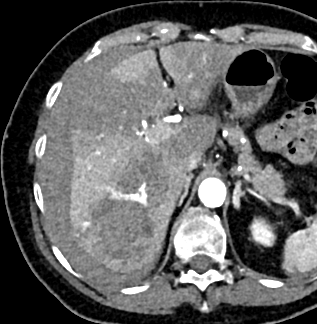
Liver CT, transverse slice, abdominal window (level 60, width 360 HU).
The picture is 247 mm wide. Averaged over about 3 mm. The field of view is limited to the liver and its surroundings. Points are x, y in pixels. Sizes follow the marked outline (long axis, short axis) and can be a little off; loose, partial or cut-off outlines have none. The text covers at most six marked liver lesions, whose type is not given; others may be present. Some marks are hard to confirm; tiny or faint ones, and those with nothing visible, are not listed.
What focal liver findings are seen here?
There is a large heterogeneous mass mostly in the right hepatic lobe.
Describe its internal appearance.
It is heterogeneous, ranging from about 40 to 180 HU.
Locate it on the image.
Location on the image: (121, 230).